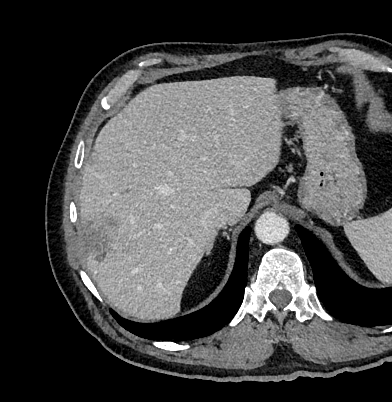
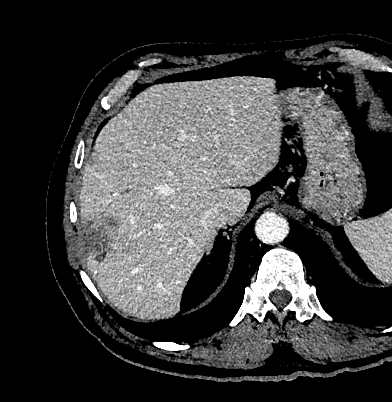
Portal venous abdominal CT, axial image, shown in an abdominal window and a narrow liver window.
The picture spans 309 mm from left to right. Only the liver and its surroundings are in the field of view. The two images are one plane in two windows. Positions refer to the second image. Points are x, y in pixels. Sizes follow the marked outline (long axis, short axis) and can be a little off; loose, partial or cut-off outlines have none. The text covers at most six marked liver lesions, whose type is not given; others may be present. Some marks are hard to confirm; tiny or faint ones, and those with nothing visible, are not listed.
Findings: This slice shows a hypoattenuating lesion in the right lobe, about 38 by 31 mm. It measures about 65 HU against about 110 HU in the liver around it.
Conclusion: Hypoattenuating lesion in the right lobe, 3.8 cm on this slice.